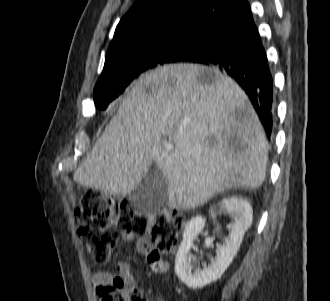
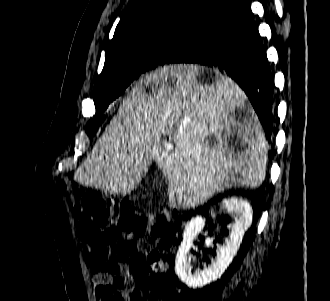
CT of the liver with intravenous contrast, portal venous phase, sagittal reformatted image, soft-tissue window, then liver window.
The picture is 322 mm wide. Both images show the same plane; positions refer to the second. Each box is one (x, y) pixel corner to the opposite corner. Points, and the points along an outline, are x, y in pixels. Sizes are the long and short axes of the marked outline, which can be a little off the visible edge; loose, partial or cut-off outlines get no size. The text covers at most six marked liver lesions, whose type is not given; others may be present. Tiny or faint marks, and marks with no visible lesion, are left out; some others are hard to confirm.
This plane shows four marked areas, which belong to three liver lesions. (1a) Hypoattenuating, poorly enhancing part, 54 by 23 mm overall, in the right liver lobe, toward the back, outline 242,102 248,102 254,115 254,124 251,130 245,135 246,146 244,151 242,153 238,153 237,155 232,155 228,151 224,142 224,133 226,131 229,131 232,125 234,124 233,113 236,106 238,106. (2) Hypoattenuating lesion in the right lobe, at (170, 84). (3) 22 by 18 mm hypoattenuating lesion in the right lobe, subcapsular, outline 199,68 213,68 217,74 216,81 214,83 211,83 210,85 202,85 201,83 198,83 196,79 196,74. (1b) 14 by 12 mm hypoattenuating part in the right hepatic lobe, toward the back, outline 207,135 215,135 218,139 217,144 215,144 214,146 208,146 205,142 205,137. Part 1a is hypoattenuating to the liver parenchyma by about 35 HU (45 versus 80 HU). It could be a cluster of lesions or two adjacent lesions that have merged.